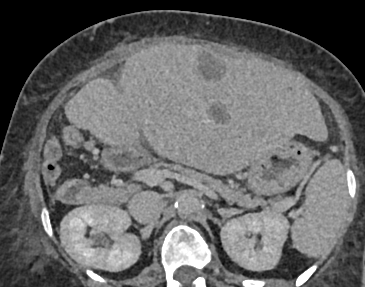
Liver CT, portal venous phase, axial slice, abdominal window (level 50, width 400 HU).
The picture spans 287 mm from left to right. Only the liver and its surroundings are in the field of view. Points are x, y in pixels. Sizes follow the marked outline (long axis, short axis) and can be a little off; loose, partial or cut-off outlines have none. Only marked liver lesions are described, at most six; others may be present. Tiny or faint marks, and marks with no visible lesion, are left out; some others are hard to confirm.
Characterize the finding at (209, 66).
Rounded hypoattenuating, poorly enhancing focal lesion in the liver, about 2.7 x 2.4 cm. It measures about 40 HU against about 80 HU in the liver around it.
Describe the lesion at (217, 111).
Hypoattenuating, poorly enhancing lesion in the liver, about 1.9 x 1.5 cm. Its attenuation is about 35 HU; the adjacent liver is about 80 HU.